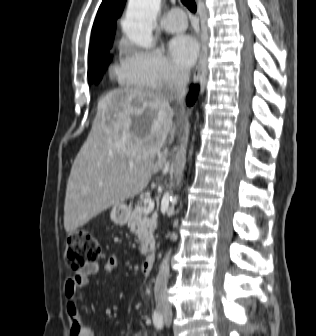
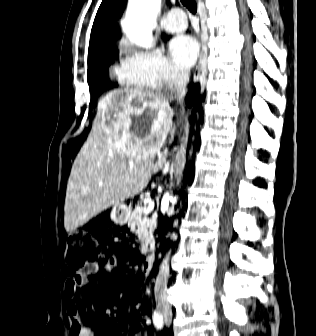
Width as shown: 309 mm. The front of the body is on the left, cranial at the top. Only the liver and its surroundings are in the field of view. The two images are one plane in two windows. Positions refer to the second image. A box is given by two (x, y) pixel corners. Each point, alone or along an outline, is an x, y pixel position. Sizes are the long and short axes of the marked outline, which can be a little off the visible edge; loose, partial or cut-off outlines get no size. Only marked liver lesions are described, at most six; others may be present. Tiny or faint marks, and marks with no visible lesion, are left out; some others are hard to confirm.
Abdominal CT, sagittal reformat, shown in an abdominal window and a narrow liver window.
There is a large lobulated heterogeneous lesion mostly in the left hepatic lobe. It is heterogeneous, ranging from about 30 to 115 HU. It may consist of adjoining lesions. Location on the image: (141, 117).